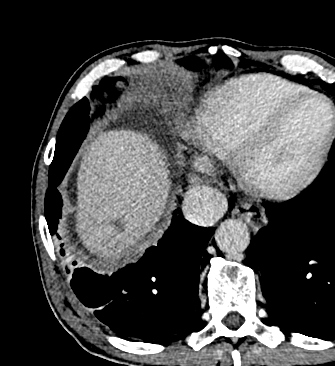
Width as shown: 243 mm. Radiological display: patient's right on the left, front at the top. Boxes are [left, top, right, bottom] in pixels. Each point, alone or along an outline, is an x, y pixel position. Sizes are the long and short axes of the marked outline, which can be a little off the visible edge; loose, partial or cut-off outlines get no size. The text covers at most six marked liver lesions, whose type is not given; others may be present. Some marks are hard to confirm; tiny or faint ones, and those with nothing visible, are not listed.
CT of the liver, transverse slice, narrow liver window (level 50, width 150 HU).
On this image: There is a hypoattenuating lesion in the right hepatic lobe, measuring about 1.1 x 0.9 cm. Its attenuation is about 40 HU; the adjacent liver is about 70 HU. Location on the image: [111, 219, 124, 231].
Impression: Hypoattenuating lesion in the right hepatic lobe, 1.1 cm on this slice.